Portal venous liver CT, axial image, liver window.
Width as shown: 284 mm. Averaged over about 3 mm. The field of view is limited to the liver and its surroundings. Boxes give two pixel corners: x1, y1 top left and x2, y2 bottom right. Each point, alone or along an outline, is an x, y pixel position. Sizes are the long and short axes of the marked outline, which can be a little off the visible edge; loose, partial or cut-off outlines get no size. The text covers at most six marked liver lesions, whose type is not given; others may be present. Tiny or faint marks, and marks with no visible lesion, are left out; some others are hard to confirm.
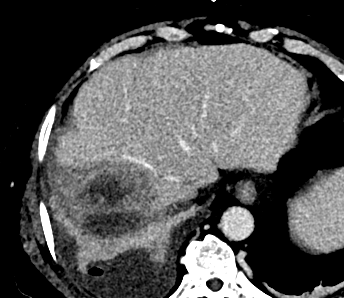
On this image: There is an oval hypoattenuating mass mainly in the right lobe, measuring about 9.2 x 6.9 cm. It measures about 60 HU against about 95 HU in the liver around it. It enhances only in part, measuring from about 20 to 85 HU. Its outline runs through 104,158 125,159 144,168 151,177 156,195 153,203 152,212 138,229 111,238 99,238 88,234 84,234 77,226 65,218 58,216 51,202 49,183 49,171 54,163 60,165 69,165 86,161 99,160.
Summary: Oval hypoattenuating mass mainly in the right lobe, 9.2 cm on this slice.